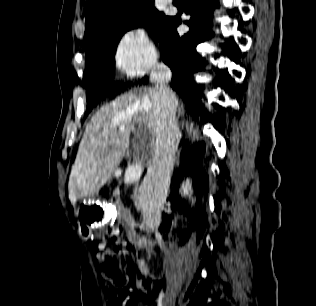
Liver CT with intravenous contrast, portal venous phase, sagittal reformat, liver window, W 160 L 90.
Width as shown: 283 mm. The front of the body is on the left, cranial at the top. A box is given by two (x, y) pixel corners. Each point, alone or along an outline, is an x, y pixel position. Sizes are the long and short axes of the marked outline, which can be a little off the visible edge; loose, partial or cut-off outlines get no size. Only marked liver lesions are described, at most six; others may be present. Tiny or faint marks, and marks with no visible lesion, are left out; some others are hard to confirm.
There is a hypoattenuating mass in the liver, measuring about 4.2 x 2.0 cm. Its attenuation is about 75 HU; the adjacent liver is about 105 HU. Outline: (141, 121) (144, 121) (145, 124) (147, 125) (148, 127) (147, 131) (149, 134) (151, 134) (153, 139) (154, 151) (147, 167) (143, 162) (136, 162) (136, 159) (133, 158) (133, 148) (135, 147) (135, 145) (132, 144) (132, 139) (134, 138) (136, 125) (139, 125).